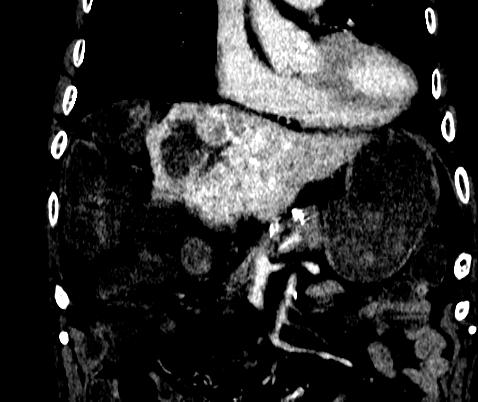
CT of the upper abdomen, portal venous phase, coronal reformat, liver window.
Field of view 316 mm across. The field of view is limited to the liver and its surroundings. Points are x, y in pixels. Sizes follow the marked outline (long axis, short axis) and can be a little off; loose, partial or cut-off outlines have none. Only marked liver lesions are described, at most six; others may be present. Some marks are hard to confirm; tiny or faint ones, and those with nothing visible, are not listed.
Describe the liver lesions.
A large mass with heterogeneous contrast enhancement is seen in the liver.
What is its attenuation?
It enhances only in part, measuring from about 35 to 180 HU. It could be a cluster of lesions or two adjacent lesions that have merged.
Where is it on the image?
Location on the image: (218, 150).